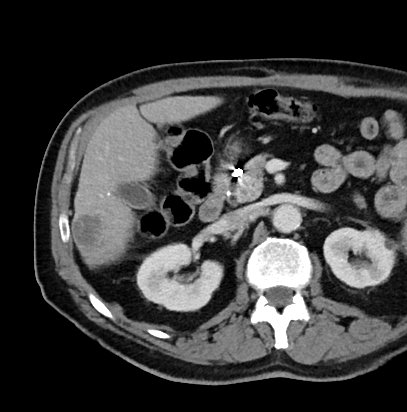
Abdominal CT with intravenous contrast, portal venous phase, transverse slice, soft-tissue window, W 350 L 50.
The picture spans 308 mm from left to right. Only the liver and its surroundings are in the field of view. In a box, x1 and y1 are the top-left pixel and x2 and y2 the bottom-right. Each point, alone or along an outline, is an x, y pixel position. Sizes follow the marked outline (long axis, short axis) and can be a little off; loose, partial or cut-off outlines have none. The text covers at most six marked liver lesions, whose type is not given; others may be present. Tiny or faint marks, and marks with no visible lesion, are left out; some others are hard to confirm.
On this image: This slice shows an oval hypoattenuating, poorly enhancing lesion in the right hepatic lobe. It is larger on the slices above. It is hypoattenuating to the liver parenchyma by about 40 HU (40 versus 80 HU). It lies at (87, 229).
Impression: Oval hypoattenuating, poorly enhancing lesion in the right hepatic lobe on this slice.